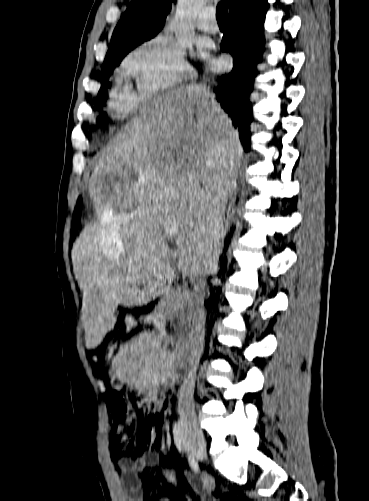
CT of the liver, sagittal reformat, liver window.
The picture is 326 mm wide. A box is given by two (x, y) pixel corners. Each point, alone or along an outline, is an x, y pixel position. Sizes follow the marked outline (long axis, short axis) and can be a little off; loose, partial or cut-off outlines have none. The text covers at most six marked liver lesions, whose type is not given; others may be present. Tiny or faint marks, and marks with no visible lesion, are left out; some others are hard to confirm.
FINDINGS: At least three marked liver lesions are seen on this plane. (1) Mildly hypoattenuating lesion, 86 by 73 mm, in the liver, outline (174, 88) (199, 88) (216, 104) (221, 113) (221, 137) (218, 142) (210, 147) (203, 167) (195, 173) (190, 173) (183, 180) (164, 178) (152, 167) (148, 160) (148, 147) (152, 134) (141, 117) (146, 102) (158, 93) (173, 91). (2) Mildly hypoattenuating mass, 47 by 41 mm, in the left hepatic lobe, outline (116, 163) (128, 163) (129, 165) (133, 165) (133, 167) (137, 170) (137, 178) (133, 184) (133, 192) (138, 203) (134, 210) (131, 210) (130, 212) (116, 212) (109, 203) (104, 203) (103, 199) (98, 194) (95, 194) (92, 189) (92, 181) (95, 174) (100, 170) (112, 168). (3) Hyperattenuating lesion in the left liver lobe, at (108, 240). Lesion 1's attenuation is about 70 HU; the adjacent liver is about 85 HU.
Conclusion: Multiple liver lesions, up to 8.6 cm here.